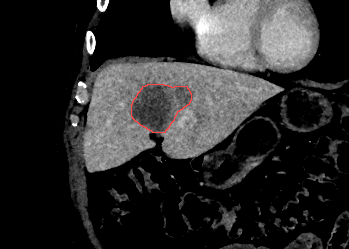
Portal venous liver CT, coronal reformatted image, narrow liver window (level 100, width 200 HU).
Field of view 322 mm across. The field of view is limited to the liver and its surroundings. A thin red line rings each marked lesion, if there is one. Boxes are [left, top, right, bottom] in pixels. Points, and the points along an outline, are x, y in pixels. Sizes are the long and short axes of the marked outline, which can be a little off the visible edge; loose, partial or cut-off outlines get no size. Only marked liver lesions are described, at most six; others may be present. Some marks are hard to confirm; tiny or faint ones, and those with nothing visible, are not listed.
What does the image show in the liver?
There is a poorly enhancing, hypoattenuating lesion in the liver, measuring about 57 x 45 mm.
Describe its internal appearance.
Its attenuation is about 55 HU; the adjacent liver is about 105 HU.